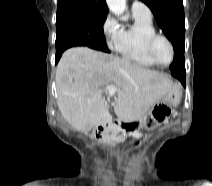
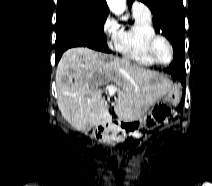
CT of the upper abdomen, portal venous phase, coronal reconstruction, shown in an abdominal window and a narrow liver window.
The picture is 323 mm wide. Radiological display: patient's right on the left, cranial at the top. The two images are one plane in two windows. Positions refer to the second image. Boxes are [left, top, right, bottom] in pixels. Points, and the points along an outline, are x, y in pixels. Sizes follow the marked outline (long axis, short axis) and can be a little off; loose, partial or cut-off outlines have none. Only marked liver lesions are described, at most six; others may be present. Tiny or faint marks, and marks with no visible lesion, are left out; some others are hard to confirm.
- Findings: This plane shows four marked areas, which belong to two liver lesions. (1a) Large faintly hypoattenuating part in the liver, at (99, 78). (2) 20 by 14 mm oval hypoattenuating focal lesion in the left liver lobe, within [149, 74, 160, 83]. (1b) Hypoattenuating part, 19 by 13 mm, in the left hepatic lobe, within [100, 55, 112, 62]. (1c) Hypoattenuating part in the right lobe, at (65, 78).
- Appearance: Part 1a's attenuation is about 100 HU; the adjacent liver is about 115 HU. Its outline is notched, as when neighboring lesions touch.
- Impression: Multiple liver lesions in both lobes. All are hypoattenuating to the liver.